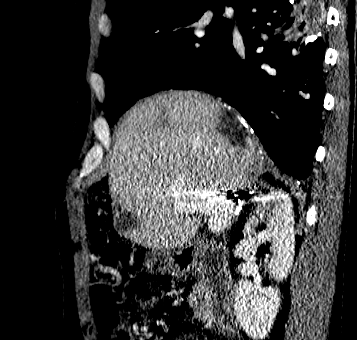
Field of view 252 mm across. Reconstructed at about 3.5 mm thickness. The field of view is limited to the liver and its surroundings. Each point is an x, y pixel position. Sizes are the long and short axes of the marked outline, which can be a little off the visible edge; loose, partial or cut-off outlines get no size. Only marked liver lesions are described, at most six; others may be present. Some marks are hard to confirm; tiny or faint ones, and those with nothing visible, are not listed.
Liver CT, portal venous phase, sagittal reconstruction, liver window.
Findings: Two marked liver lesions are seen on this plane. (1) 30 x 19 mm oval poorly enhancing, hypoattenuating lesion in the liver, subcapsular, at (230, 125). (2) 17 x 16 mm rounded poorly enhancing, hypoattenuating focal lesion in the liver, subcapsular, at (125, 221). Lesion 1's attenuation is about 35 HU; the adjacent liver is about 85 HU.
Summary: Two liver lesions, the largest 3.0 cm on this plane.